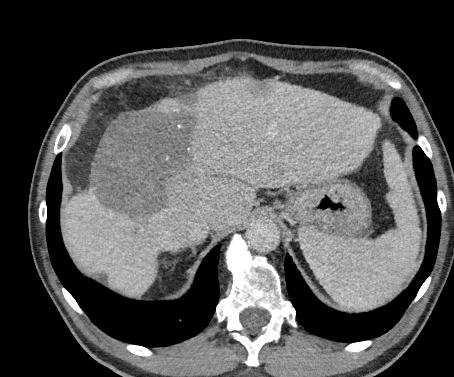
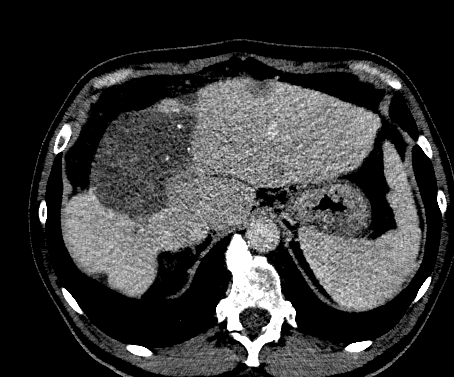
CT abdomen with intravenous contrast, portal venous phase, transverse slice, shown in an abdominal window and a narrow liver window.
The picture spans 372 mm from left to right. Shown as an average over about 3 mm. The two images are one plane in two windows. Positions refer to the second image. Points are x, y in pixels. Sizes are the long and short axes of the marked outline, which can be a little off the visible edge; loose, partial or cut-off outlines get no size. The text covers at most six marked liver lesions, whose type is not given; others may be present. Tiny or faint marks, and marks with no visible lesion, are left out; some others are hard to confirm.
Description: At least three marked liver lesions are seen on this slice. (1) Hypoattenuating, poorly enhancing lesion, 106 x 71 mm, mostly in the right hepatic lobe, subcapsular, at (145, 151). (2) 22 x 16 mm hypoattenuating lesion in the left liver lobe, subcapsular, at (261, 88). (3) Hypoattenuating lesion in the right liver lobe, posteriorly, at (104, 277). Lesion 1's attenuation is about 45 HU; the adjacent liver is about 95 HU.
IMPRESSION: Multiple liver lesions in both lobes, up to 10.6 cm here. All are hypoattenuating to the liver.